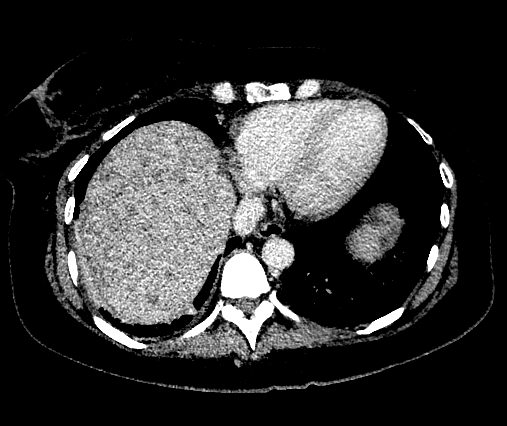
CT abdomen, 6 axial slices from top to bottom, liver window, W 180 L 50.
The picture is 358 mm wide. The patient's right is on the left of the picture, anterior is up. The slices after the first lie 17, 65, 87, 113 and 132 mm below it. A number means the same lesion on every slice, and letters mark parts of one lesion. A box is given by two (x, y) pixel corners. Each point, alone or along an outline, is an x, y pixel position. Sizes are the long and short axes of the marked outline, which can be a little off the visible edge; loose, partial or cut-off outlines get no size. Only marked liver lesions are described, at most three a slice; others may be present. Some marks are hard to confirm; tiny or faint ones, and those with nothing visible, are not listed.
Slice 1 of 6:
(1) A hypoattenuating lesion is seen in the right hepatic lobe, posteriorly; it measures about 0.3 cm on this slice. At this size it is too small to characterize. Location on the image: (167, 273)-(170, 276).
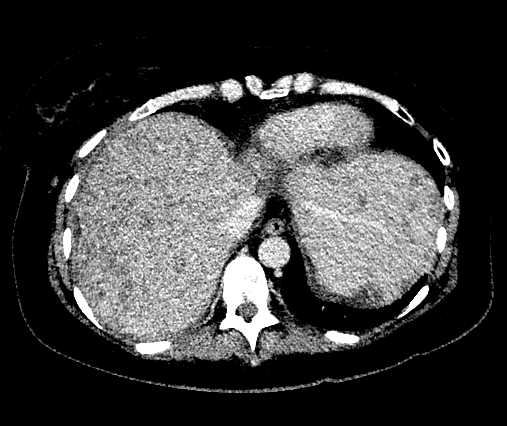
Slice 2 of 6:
This slice shows two marked liver lesions. (2) 0.8 cm hypoattenuating lesion in the left liver lobe, within (411, 175)-(419, 184). (3) Hypoattenuating lesion, 0.6 x 0.4 cm, in the right lobe, toward the back, within (96, 291)-(103, 297). Both are too small to characterize.
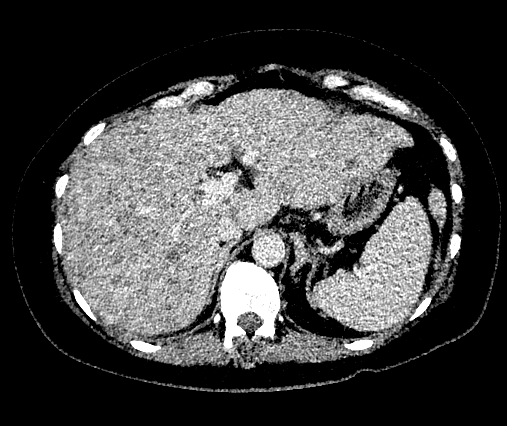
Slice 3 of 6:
Three marked liver lesions are seen on this slice. (4) Hypoattenuating lesion in the right lobe, at (173, 255). (5) Hypoattenuating lesion in the left hepatic lobe, at (351, 162). (6) 0.3 cm hypoattenuating lesion in the right lobe, posteriorly, within (172, 280)-(176, 282). Lesion 6 is too small to characterize.
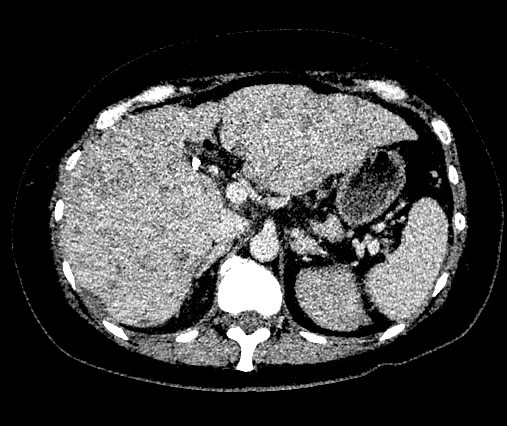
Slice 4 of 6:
Three focal liver lesions are marked on this slice. (7) Oval hypoattenuating focal lesion, 1.0 x 0.7 cm, in the right hepatic lobe, posteriorly, within (108, 280)-(117, 293). (8) Hypoattenuating lesion, in the left liver lobe, at (237, 148). (9) Hypoattenuating lesion, 0.5 cm, in the right hepatic lobe, within (75, 228)-(81, 233). At this size, lesion 9 is too small to characterize. Lesion 7's attenuation is about 45 HU; the adjacent liver is about 80 HU.
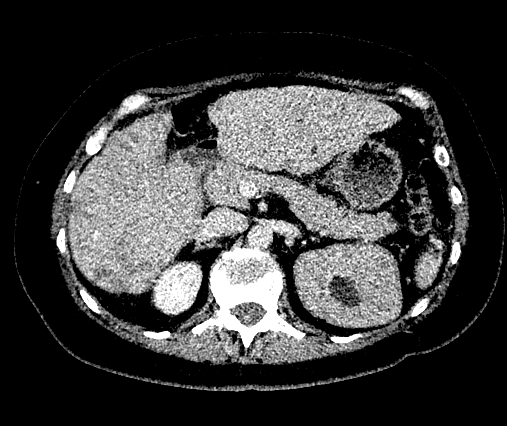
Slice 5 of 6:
(7) A hypoattenuating lesion is seen in the right lobe, toward the back. It measures about 60 HU against about 80 HU in the liver around it. Its outline is notched, as when neighboring lesions touch. Location on the image: (101, 274).
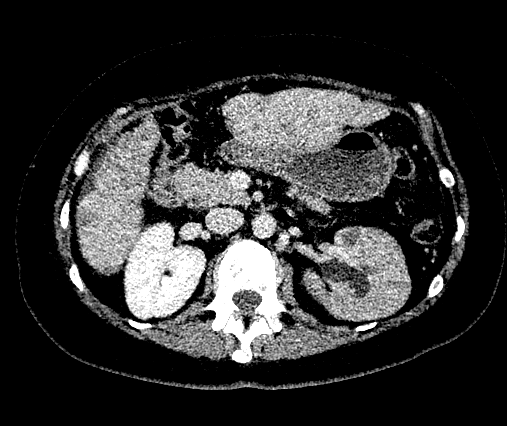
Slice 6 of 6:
(10) There is a hypoattenuating lesion in the right liver lobe. Location on the image: (84, 222).
Impression: More than 15 liver lesions are marked in the scan in both lobes.